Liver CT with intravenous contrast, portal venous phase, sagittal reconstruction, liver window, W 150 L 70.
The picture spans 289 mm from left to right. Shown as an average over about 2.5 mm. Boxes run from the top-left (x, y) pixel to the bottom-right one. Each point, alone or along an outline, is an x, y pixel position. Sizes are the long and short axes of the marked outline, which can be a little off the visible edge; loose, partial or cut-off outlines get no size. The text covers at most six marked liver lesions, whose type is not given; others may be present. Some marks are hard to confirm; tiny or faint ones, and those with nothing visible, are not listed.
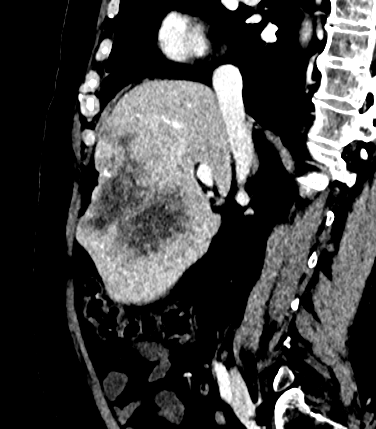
Lobulated hypoattenuating lesion mostly in the left hepatic lobe, about 10.6 x 6.8 cm overall. Its attenuation is about 55 HU; the adjacent liver is about 95 HU. It enhances only in part, measuring from about 25 to 85 HU. Its outline is notched, as when neighboring lesions touch. Position: (82, 131) to (192, 258).